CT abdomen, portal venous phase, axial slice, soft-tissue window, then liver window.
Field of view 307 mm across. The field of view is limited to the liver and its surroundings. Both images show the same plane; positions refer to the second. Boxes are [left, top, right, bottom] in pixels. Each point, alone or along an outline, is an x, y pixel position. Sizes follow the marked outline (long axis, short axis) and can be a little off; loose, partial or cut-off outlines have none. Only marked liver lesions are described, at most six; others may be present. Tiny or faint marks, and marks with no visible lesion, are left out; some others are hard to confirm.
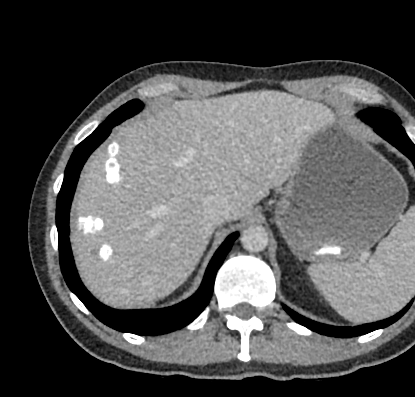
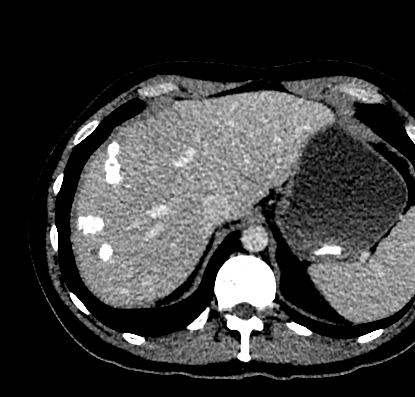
- Findings: Four focal liver lesions are marked on this slice. (1) 20 x 13 mm markedly hyperattenuating lesion in the right hepatic lobe, outline 84,215 91,215 100,218 103,223 102,227 99,230 91,232 82,231 78,227 77,222 78,219. (2) 18 x 11 mm ovoid markedly hyperattenuating lesion in the right lobe, outline 110,159 115,160 119,168 119,176 115,182 110,182 106,178 105,166. (3) Round markedly hyperattenuating lesion, 10 x 10 mm, in the right liver lobe, posteriorly, outline 102,247 107,247 109,250 109,256 105,259 101,259 97,255 98,250. (4) Hyperattenuating focal lesion in the right liver lobe, anteriorly, at (113, 148).
- Impression: Multiple liver lesions in the right lobe, up to 2.0 cm here. All are hyperattenuating to the liver.